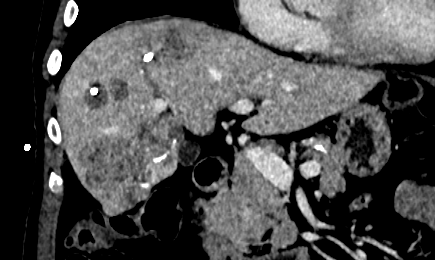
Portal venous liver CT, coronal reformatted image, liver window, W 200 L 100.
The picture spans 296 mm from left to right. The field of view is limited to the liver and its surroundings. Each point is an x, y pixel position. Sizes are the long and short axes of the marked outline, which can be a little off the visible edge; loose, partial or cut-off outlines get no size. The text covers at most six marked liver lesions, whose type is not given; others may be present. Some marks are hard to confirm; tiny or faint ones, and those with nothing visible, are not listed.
This plane shows at least four marked areas, which belong to at least two liver lesions. (1a) Large hypoattenuating part mainly in the right lobe, subcapsular, at (125, 165). (2) Hypoattenuating focal lesion, in the liver, at (176, 44). This plane passes near its edge. (1b) Rounded hypoattenuating part, 1.5 x 1.4 cm, in the right hepatic lobe, at (95, 100). (1c) 1.4 x 1.2 cm hypoattenuating part in the right lobe, at (119, 89). Part 1a measures about 85 HU against about 110 HU in the liver around it. It is heterogeneous, ranging from about 55 to 115 HU.